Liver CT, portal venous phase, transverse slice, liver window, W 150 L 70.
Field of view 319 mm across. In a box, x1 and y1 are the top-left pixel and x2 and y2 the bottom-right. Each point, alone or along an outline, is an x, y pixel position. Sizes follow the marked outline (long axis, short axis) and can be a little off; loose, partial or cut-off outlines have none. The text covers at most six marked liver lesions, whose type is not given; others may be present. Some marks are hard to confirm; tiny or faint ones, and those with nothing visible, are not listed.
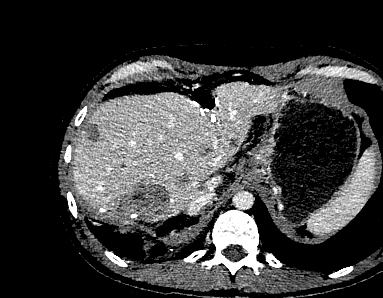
Findings: Five marked liver lesions are seen on this slice. (1) Hypoattenuating lesion, in the right hepatic lobe, posteriorly, at (144, 201). (2) 1.6 x 1.3 cm poorly enhancing, hypoattenuating lesion in the right liver lobe, outline 89,124 94,124 98,128 99,138 96,141 89,140 85,135 84,129. (3) Hypoattenuating lesion, 1.0 x 0.9 cm, in the liver, outline 202,145 206,145 210,147 210,151 205,155 202,155 200,153. (4) Hypoattenuating, poorly enhancing lesion, 1.0 x 0.8 cm, in the liver, outline 183,175 186,175 189,180 187,183 180,184 178,182 178,178. (5) 0.7 cm hypoattenuating lesion in the liver, outline 232,139 236,140 235,146 231,146 230,144 230,140. Lesion 5 is too small to characterize. Lesion 1 is hypoattenuating to the liver parenchyma by about 30 HU (60 versus 90 HU).
Summary: Multiple liver lesions. All are hypoattenuating to the liver.